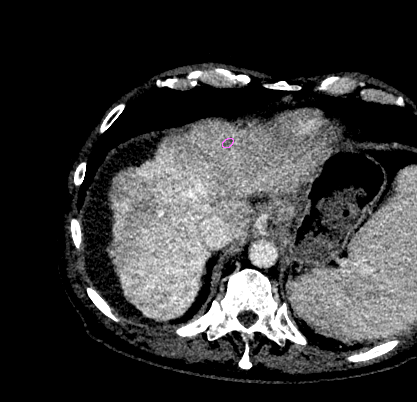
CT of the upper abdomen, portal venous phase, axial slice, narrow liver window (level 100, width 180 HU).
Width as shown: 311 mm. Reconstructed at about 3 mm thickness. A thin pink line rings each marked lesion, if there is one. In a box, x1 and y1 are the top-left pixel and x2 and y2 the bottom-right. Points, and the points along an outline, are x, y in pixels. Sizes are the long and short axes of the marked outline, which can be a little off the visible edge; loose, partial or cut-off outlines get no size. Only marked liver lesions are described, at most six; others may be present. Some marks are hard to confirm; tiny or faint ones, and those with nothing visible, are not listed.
Findings: This slice shows a hypoattenuating lesion in the left lobe, about 0.8 x 0.5 cm.
Impression: Hypoattenuating lesion in the left lobe, 8 mm on this slice.